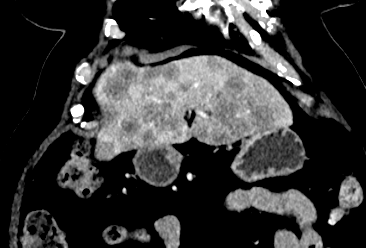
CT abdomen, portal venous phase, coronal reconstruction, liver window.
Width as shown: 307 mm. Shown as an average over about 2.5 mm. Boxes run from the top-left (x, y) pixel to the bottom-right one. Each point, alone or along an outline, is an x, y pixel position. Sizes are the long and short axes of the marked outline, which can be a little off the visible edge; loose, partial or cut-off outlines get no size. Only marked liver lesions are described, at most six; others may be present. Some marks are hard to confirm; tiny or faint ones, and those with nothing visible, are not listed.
One marked liver lesion appears as five separate parts on this plane. (1a) Large hypoattenuating part in the liver, at (156, 115). (1b) Large hypoattenuating part, in the left lobe, at (240, 106). (1c) Rounded hypoattenuating part, 16 x 14 mm, in the liver, abutting the liver capsule, outline 101,143 109,143 114,146 113,154 107,159 103,159 97,154 98,146. (1d) 14 x 11 mm ovoid hypoattenuating part in the left lobe, subcapsular, outline 209,57 220,58 223,62 222,66 216,69 211,69 207,63. (1e) 8 mm hypoattenuating part in the left hepatic lobe, outline 181,83 187,83 188,88 185,91 180,87. Part 1a measures about 80 HU against about 100 HU in the liver around it. It could be a cluster of lesions or two adjacent lesions that have merged.